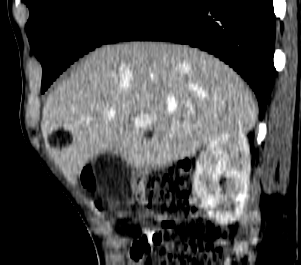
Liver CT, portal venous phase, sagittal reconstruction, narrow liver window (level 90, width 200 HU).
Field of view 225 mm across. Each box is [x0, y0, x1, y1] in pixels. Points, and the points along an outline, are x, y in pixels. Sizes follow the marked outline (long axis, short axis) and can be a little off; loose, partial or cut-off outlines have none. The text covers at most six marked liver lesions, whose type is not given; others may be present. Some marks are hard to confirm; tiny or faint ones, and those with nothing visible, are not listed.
Description: This plane shows two marked liver lesions. (1) Hypoattenuating lesion, 19 x 15 mm, in the liver, within [48, 127, 72, 146]. (2) Hypoattenuating lesion, 8 x 6 mm, in the right liver lobe, within [145, 131, 152, 140]. At this size, lesion 2 is too small to characterize. Lesion 1 measures about 5 HU against about 115 HU in the liver around it. It is well circumscribed.
IMPRESSION: Two liver lesions, the largest 1.9 cm on this plane.